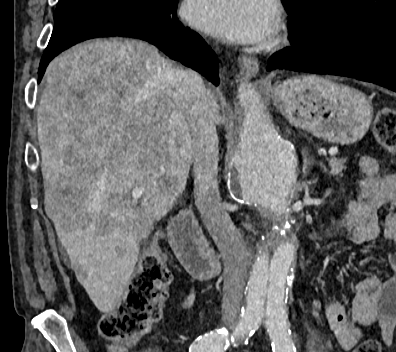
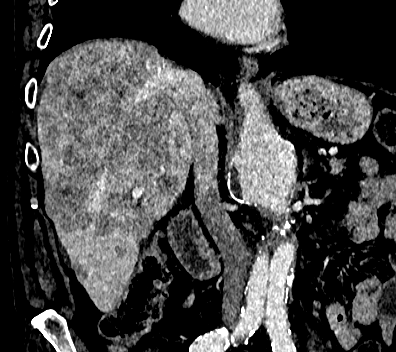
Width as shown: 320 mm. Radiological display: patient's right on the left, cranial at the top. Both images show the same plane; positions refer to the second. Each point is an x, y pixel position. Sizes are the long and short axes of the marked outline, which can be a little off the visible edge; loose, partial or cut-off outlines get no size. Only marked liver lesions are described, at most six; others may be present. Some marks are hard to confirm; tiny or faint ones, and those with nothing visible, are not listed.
Abdominal CT, portal venous phase, coronal reformat, soft-tissue window, then liver window.
Description: There are at least four marked areas on this plane; they are parts of at least two liver lesions. (1a) Large hypoattenuating part in the right hepatic lobe, at (68, 197). (1b) Large hypoattenuating part, in the right liver lobe, at (103, 91). (2) 1.4 x 0.9 cm hypoattenuating lesion in the right hepatic lobe, abutting the liver capsule, at (80, 271). (1c) 1.0 x 0.8 cm hypoattenuating part in the right liver lobe, at (122, 252). Part 1a measures about 70 HU against about 95 HU in the liver around it. Its outline is notched, as when neighboring lesions touch.
Summary: Multiple liver lesions in the right lobe. All are hypoattenuating to the liver.